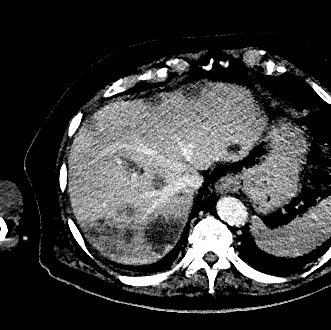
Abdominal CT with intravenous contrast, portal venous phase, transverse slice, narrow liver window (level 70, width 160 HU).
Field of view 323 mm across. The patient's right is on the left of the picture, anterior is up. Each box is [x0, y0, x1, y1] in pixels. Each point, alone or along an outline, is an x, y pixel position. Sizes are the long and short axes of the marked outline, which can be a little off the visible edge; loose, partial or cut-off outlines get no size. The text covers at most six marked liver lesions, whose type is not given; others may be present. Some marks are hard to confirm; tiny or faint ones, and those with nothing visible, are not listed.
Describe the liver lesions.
This slice shows seven marked areas, which belong to six liver lesions. (1a) Poorly enhancing, hypoattenuating part, 9.6 x 3.9 cm overall, mostly in the right hepatic lobe, outline 154,214 173,214 183,218 182,228 177,239 161,253 154,251 142,243 138,237 135,243 130,246 127,253 117,256 111,253 100,240 89,236 87,233 99,219 111,220 118,224 130,223 135,229 139,230 149,217. (2) Hypoattenuating, poorly enhancing lesion in the left liver lobe, subcapsular, at (195, 90). It is larger on the slices below. (3) Round poorly enhancing, hypoattenuating lesion, 1.5 x 1.4 cm, in the right lobe, outline 156,174 162,176 165,181 165,184 161,188 158,189 154,188 152,185 152,179. (4) Ovoid hypoattenuating, poorly enhancing focal lesion, 1.6 x 1.2 cm, in the liver, outline 152,94 156,94 161,97 161,102 159,104 150,105 146,102 145,100 146,98 149,95. (5) Hypoattenuating lesion in the right liver lobe, at (91, 124). It is larger on the slices below. (6) 1.3 x 1.0 cm hypoattenuating lesion in the left liver lobe, outline 232,144 238,144 240,147 240,149 236,153 231,153 227,149.
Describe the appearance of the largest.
Part 1a measures about 35 HU against about 80 HU in the liver around it. It may consist of adjoining lesions.